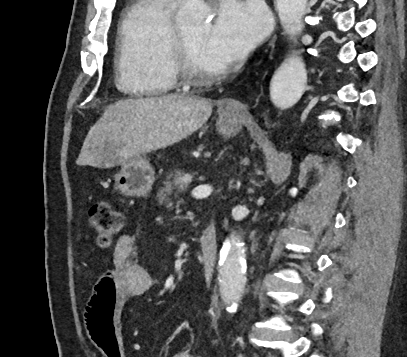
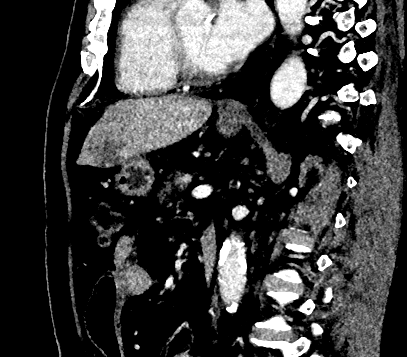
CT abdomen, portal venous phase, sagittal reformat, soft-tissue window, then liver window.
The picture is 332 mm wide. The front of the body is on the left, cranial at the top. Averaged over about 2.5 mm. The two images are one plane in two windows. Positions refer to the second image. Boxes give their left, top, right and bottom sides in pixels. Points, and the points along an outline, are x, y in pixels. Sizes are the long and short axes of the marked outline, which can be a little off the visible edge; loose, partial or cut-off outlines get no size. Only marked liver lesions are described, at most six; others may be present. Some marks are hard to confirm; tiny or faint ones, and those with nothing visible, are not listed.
{"findings": "A hypoattenuating mass is seen in the left lobe, subcapsular.", "appearance": "Its attenuation is about 60 HU; the adjacent liver is about 80 HU.", "position": "It lies at (107, 147).", "impression": "Hypoattenuating mass in the left lobe on this plane."}